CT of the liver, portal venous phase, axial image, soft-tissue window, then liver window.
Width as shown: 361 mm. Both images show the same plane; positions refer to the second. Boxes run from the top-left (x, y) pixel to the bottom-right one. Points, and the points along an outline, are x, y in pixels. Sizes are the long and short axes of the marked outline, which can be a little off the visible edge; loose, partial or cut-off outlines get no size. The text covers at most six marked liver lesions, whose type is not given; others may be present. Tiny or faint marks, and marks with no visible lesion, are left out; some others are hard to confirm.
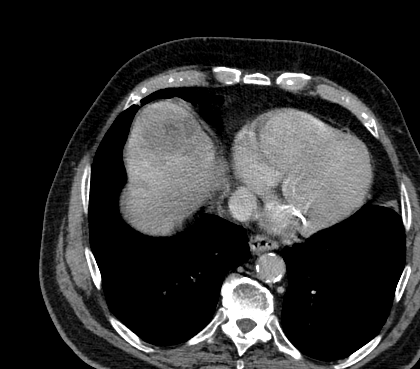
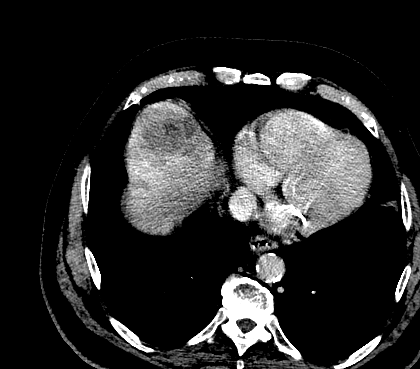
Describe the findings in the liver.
This slice shows a hypoattenuating lesion in the liver, about 51 x 41 mm.
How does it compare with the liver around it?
It measures about 60 HU against about 90 HU in the liver around it.
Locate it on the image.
Outline: 155,111 173,111 189,118 192,121 195,126 195,134 193,137 195,149 193,154 190,155 184,155 180,153 161,154 156,153 145,146 141,134 142,127 146,119.